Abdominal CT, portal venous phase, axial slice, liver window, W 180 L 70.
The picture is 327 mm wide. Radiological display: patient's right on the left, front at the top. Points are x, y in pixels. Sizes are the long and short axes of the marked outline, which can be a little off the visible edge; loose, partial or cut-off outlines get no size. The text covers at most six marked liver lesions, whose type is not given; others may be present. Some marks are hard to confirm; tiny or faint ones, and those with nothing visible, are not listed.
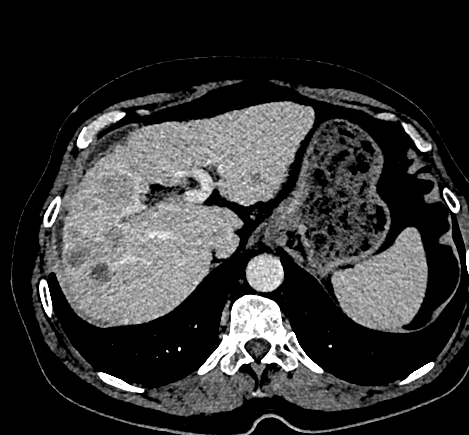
This slice shows five marked areas, which belong to four liver lesions. (1) Round slightly hypoattenuating lesion, 25 by 24 mm, in the right lobe, at (117, 189). (2a) 20 by 12 mm ovoid hypoattenuating part in the right liver lobe, at (80, 251). (3) 15 by 14 mm hypoattenuating lesion in the right hepatic lobe, at (113, 236). (2b) 15 by 14 mm round poorly enhancing, hypoattenuating part in the right hepatic lobe, at (101, 273). (4) Rounded hypoattenuating lesion, 10 by 9 mm, in the left hepatic lobe, at (256, 178). Lesion 1's attenuation is about 80 HU; the adjacent liver is about 95 HU.